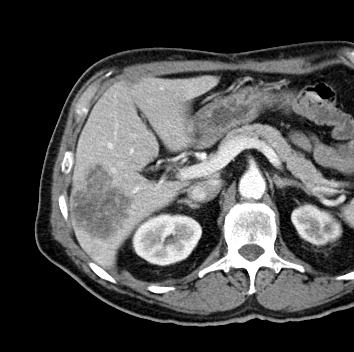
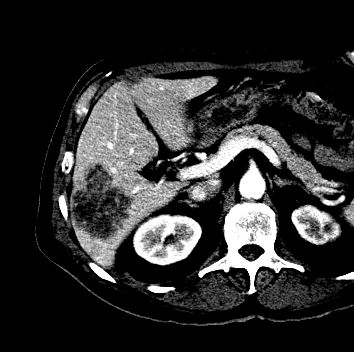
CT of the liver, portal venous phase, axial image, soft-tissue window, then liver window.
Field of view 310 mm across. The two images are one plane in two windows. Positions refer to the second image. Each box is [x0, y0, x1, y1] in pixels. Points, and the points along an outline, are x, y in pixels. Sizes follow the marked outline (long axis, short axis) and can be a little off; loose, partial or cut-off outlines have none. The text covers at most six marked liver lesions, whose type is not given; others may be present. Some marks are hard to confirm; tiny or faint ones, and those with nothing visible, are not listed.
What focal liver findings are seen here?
There is a poorly enhancing, hypoattenuating lesion in the right liver lobe, measuring about 66 x 54 mm.
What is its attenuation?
It is hypoattenuating to the liver parenchyma by about 70 HU (55 versus 125 HU).
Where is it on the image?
Its outline runs through 94,165 100,165 110,174 113,182 119,186 131,199 130,207 128,210 128,216 122,222 121,226 117,231 113,235 105,239 94,237 83,229 78,227 75,224 71,214 73,194 81,187 89,167.